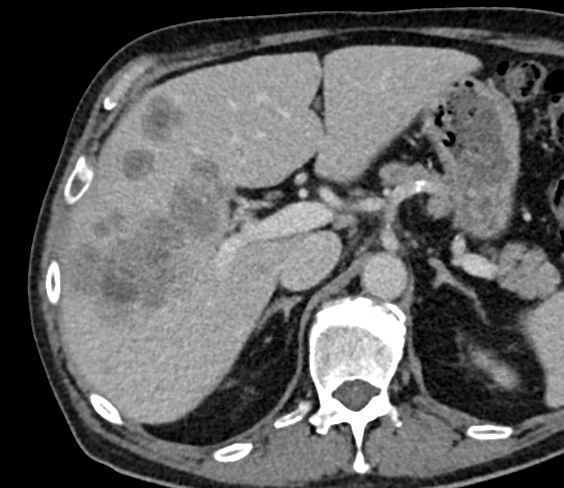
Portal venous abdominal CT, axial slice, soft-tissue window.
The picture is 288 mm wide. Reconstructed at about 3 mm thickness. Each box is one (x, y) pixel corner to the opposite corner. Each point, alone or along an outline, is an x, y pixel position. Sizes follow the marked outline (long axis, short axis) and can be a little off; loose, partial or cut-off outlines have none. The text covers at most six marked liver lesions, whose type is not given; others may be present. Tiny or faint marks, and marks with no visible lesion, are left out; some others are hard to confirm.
On this image: This slice shows three marked areas, which belong to two liver lesions. (1a) Lobulated hypoattenuating part in the right lobe, 9.9 x 5.5 cm overall, outline 204,159 216,164 219,179 231,189 218,206 214,231 203,238 188,239 180,247 182,284 164,305 142,311 129,324 107,324 95,305 69,285 66,268 70,252 93,240 94,223 111,211 127,216 165,212 175,187. (2) 2.4 x 2.0 cm round hypoattenuating, poorly enhancing focal lesion in the right lobe, toward the front, outline 156,96 167,98 182,113 180,123 163,140 150,139 144,134 142,128 142,116 150,100. (1b) Rounded hypoattenuating, poorly enhancing part, 1.8 x 1.6 cm, in the right lobe, anteriorly, outline 132,149 146,150 153,156 152,170 137,179 127,178 121,167 121,157 125,152. Part 1a is hypoattenuating to the liver parenchyma by about 40 HU (65 versus 105 HU). It enhances only in part, measuring from about 35 to 95 HU. It could be a cluster of lesions or two adjacent lesions that have merged.
Summary: Multiple liver lesions in the right lobe, up to 9.9 cm here. All are hypoattenuating to the liver.